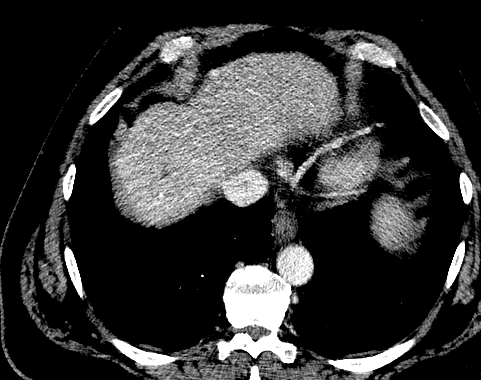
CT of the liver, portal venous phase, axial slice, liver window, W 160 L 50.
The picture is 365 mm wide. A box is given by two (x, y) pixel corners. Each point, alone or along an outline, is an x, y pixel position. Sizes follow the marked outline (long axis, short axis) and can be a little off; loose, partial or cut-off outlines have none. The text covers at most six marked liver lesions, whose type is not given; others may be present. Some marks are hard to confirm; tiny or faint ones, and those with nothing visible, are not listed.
- Findings: This slice shows a hypoattenuating lesion in the liver, about 6 mm.
- Position: Its bounding box is (162, 168)-(168, 176).
- Impression: Hypoattenuating lesion in the liver, 6 mm on this slice.